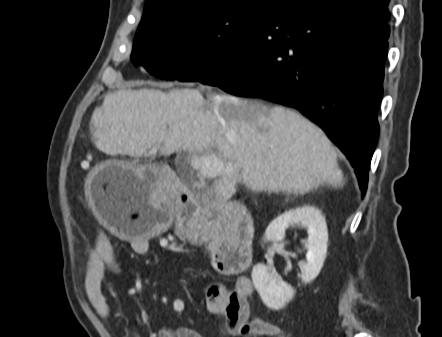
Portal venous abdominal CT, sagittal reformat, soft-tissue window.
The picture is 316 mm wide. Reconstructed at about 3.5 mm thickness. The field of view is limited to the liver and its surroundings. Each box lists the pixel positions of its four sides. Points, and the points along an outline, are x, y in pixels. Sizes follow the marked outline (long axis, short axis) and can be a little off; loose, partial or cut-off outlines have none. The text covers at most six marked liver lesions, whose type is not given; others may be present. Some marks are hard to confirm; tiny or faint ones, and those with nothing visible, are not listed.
Hypoattenuating, poorly enhancing lesion in the right hepatic lobe. It measures about 55 HU against about 90 HU in the liver around it. Location on the image: (230, 110).